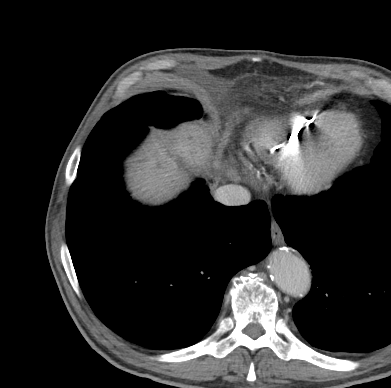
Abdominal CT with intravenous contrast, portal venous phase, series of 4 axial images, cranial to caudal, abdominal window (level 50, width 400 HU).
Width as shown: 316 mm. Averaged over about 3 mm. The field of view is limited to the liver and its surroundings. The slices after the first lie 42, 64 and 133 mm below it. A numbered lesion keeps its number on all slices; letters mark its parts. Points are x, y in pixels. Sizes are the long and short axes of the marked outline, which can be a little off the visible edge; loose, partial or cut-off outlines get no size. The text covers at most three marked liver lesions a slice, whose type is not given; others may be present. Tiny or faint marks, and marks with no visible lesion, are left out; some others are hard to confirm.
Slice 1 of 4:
(1) There is a hypoattenuating lesion in the liver. This slice passes near its upper end. Position: (159, 165).
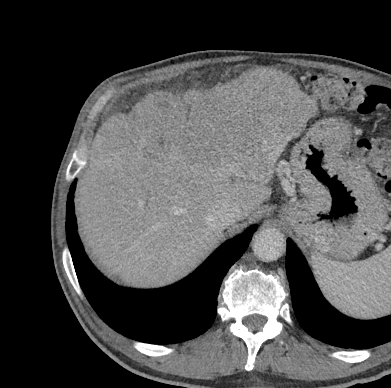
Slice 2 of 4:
(2) A large lobulated almost isoattenuating lesion is seen mostly in the left hepatic lobe. It measures about 70 HU against about 75 HU in the liver around it. It may consist of adjoining lesions. It lies at (247, 119).
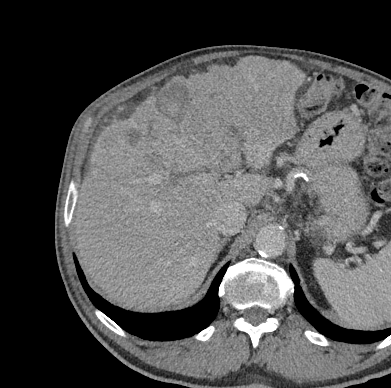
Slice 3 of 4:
There are at least three marked areas on this slice; they are parts of at least two liver lesions. (2a) Rounded hypoattenuating part, in the liver, at (173, 102). This slice passes near its lower end. (2b) Hypoattenuating part in the left lobe, at (235, 134). This slice passes near its lower end. (3) Round hypoattenuating focal lesion, 14 x 12 mm, in the right lobe, at (133, 136). Part 2a is hypoattenuating to the liver parenchyma by about 25 HU (45 versus 70 HU).
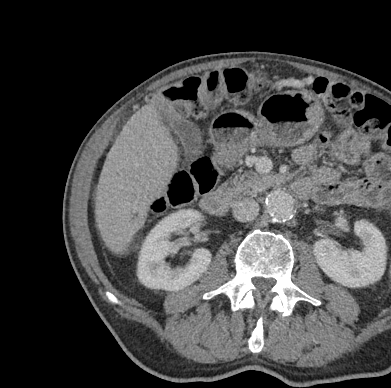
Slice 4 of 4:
(4) There is a hypoattenuating focal lesion in the right hepatic lobe. Position: (135, 217).
Impression: Four marked liver lesions are seen on these slices in both lobes.